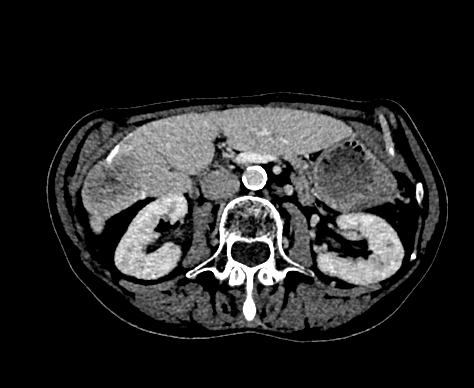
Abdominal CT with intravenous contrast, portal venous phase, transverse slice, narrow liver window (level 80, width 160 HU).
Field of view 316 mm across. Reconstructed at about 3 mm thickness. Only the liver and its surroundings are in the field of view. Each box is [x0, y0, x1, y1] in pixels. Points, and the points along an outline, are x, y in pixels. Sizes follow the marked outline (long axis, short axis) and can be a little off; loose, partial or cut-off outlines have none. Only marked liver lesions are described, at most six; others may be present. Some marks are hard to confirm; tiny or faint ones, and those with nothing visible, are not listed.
FINDINGS: An ovoid hypoattenuating mass is seen in the right liver lobe; it measures about 42 by 30 mm on this slice. It measures about 70 HU against about 90 HU in the liver around it. Outline: 119,154 131,156 136,163 136,174 139,185 137,193 128,200 117,200 104,206 92,204 89,202 85,194 85,189 89,178 99,167 108,163.
Conclusion: Ovoid hypoattenuating mass, 4.2 cm, in the right liver lobe.